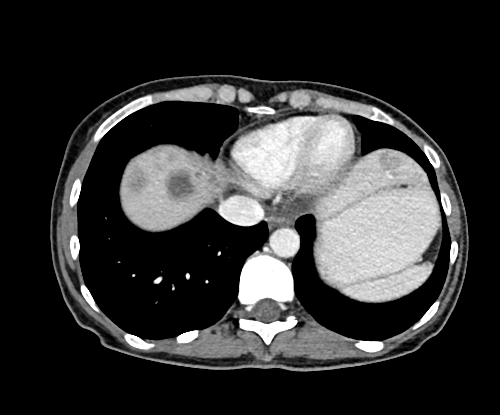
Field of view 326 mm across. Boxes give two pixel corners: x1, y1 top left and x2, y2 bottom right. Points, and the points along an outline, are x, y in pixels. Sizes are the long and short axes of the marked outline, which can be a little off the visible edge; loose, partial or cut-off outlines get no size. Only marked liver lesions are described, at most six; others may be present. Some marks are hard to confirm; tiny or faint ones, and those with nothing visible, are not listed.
Liver CT with intravenous contrast, portal venous phase, transverse slice, abdominal window (level 50, width 350 HU).
On this image: At least four marked liver lesions are seen on this slice. (1) 22 x 20 mm hypoattenuating focal lesion mostly in the right hepatic lobe, outline 177,170 188,172 193,177 195,182 195,192 185,200 173,199 169,195 166,188 165,181 167,175 170,172. (2) Oval hypoattenuating lesion, in the right lobe, at (137, 179). This slice passes near its upper end. (3) Hypoattenuating lesion, in the left liver lobe, at (384, 159). It is larger on the slices below. (4) Hypoattenuating lesion in the liver, at (216, 179). This slice passes near its upper end. Lesion 1's attenuation is about 30 HU; the adjacent liver is about 120 HU.
Conclusion: Multiple liver lesions in both lobes. All are hypoattenuating to the liver.